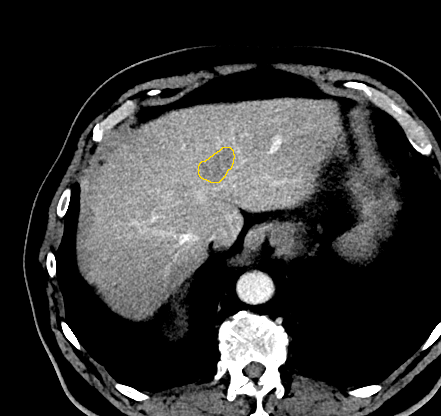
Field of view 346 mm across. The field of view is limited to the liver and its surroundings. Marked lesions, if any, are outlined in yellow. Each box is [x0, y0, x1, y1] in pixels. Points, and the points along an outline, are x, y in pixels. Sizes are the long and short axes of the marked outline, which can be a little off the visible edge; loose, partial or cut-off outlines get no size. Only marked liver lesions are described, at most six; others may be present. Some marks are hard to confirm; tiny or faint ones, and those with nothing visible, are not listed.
Liver CT with intravenous contrast, portal venous phase, axial image, narrow liver window (level 60, width 200 HU).
FINDINGS: Ovoid hypoattenuating mass in the left liver lobe, about 3.2 x 2.0 cm. It measures about 70 HU against about 90 HU in the liver around it.
Conclusion: Ovoid hypoattenuating mass in the left liver lobe, up to 3.2 cm here.